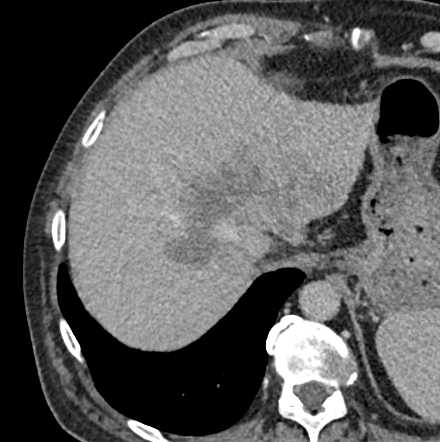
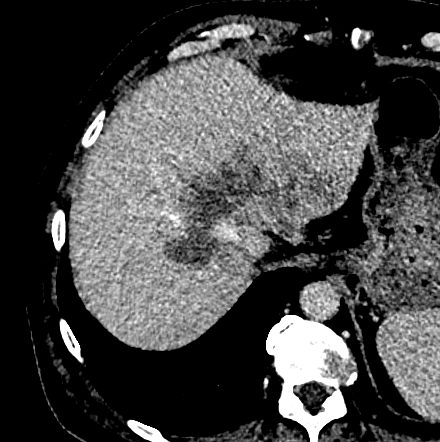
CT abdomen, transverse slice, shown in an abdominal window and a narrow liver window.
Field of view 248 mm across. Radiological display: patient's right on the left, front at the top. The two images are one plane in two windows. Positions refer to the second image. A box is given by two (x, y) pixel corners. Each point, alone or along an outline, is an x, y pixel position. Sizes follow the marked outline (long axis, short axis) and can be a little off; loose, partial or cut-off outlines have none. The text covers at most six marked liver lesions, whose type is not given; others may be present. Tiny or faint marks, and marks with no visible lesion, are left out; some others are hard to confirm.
FINDINGS: There is a large hypoattenuating lesion in the liver. It is hypoattenuating to the liver parenchyma by about 30 HU (65 versus 95 HU). It is heterogeneous, ranging from about 30 to 95 HU. It may consist of adjoining lesions. Position: (238, 190).
IMPRESSION: Large hypoattenuating lesion in the liver on this slice.